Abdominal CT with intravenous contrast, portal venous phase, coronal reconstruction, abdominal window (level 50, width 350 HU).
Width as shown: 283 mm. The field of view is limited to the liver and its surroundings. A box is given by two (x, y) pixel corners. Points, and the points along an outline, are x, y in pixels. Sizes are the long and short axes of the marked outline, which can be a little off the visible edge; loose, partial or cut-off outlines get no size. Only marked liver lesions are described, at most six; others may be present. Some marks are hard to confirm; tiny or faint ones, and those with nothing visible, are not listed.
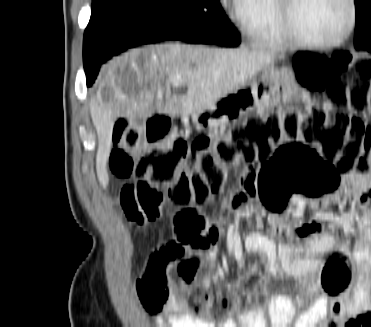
On this image: There is a large hypoattenuating mass lesion mainly in the right lobe, abutting the liver capsule. Its attenuation is about 75 HU; the adjacent liver is about 105 HU. It enhances unevenly, from about 40 to 115 HU. Position: (144, 81).
Summary: Large hypoattenuating mass lesion mainly in the right lobe.